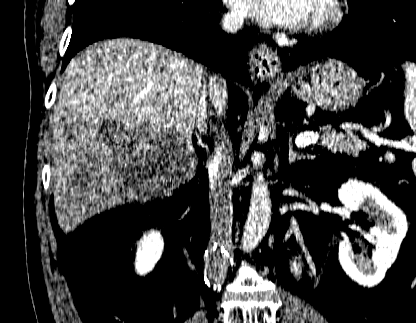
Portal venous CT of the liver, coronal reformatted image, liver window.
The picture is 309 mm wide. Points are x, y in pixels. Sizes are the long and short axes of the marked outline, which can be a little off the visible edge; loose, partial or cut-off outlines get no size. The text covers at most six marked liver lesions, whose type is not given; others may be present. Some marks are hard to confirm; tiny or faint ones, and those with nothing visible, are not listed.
{"findings": "One marked liver lesion appears as two separate parts on this plane. (1a) 76 x 60 mm poorly enhancing, hypoattenuating part in the right lobe, subcapsular, at (147, 166). (1b) Hypoattenuating part in the right hepatic lobe, at (84, 183).", "appearance": "Part 1a's attenuation is about 45 HU; the adjacent liver is about 85 HU."}